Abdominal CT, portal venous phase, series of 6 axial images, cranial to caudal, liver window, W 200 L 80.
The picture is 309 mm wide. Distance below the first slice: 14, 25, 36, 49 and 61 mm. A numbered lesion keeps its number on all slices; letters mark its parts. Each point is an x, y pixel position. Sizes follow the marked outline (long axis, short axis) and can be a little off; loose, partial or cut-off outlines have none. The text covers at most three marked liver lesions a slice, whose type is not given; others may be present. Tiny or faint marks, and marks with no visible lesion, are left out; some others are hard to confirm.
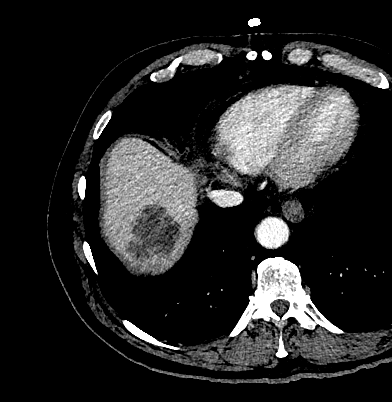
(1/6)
(1) There is a round hypoattenuating lesion in the right liver lobe, measuring about 46 x 39 mm. It measures about 40 HU against about 100 HU in the liver around it. Its margin is well defined.
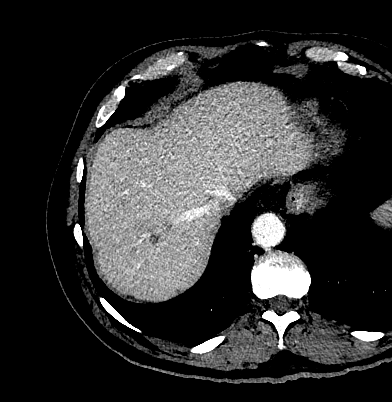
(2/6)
(1) There is a hypoattenuating, poorly enhancing lesion in the right liver lobe. It is larger on the slices above. Its attenuation is about 50 HU; the adjacent liver is about 105 HU. Position: (154, 238).
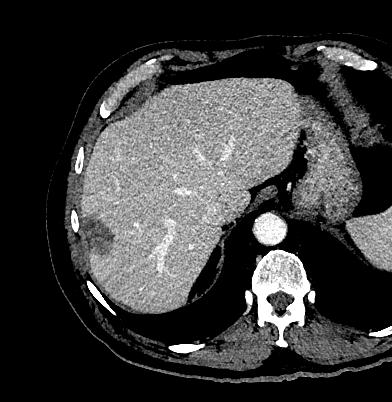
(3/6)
(2) There is a poorly enhancing, hypoattenuating mass in the right lobe. This slice passes near its upper end. It measures about 55 HU against about 105 HU in the liver around it. Position: (97, 238).
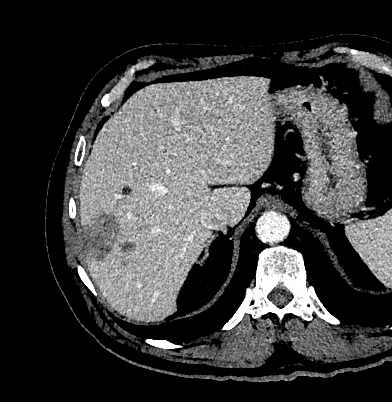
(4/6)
This slice shows two marked liver lesions. (2) Lobulated hypoattenuating lesion, 44 x 38 mm overall, in the right hepatic lobe, at (98, 238). (3) Hypoattenuating lesion, 7 mm, in the right liver lobe, at (126, 190). At this size, lesion 3 is too small to characterize. Lesion 2 measures about 70 HU against about 110 HU in the liver around it. It may consist of adjoining lesions.
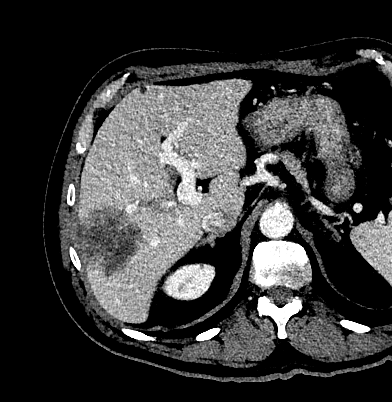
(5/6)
Two focal liver lesions are marked on this slice. (2) Rounded poorly enhancing, hypoattenuating lesion, 55 x 52 mm, in the right liver lobe, at (106, 237). (4) 6 mm hypoattenuating focal lesion in the right lobe, anteriorly, at (142, 89). At this size, lesion 4 is too small to characterize. Lesion 2's attenuation is about 50 HU; the adjacent liver is about 110 HU.
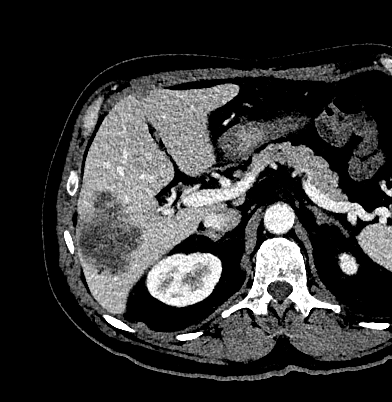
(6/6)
(2) This slice shows a hypoattenuating, poorly enhancing mass lesion in the right hepatic lobe, about 67 x 52 mm. It is hypoattenuating to the liver parenchyma by about 65 HU (50 versus 115 HU).
IMPRESSION: These slices show four marked liver lesions in the right lobe. The largest spans 53 mm transverse, 68 mm anteroposterior and 66 mm craniocaudal, volume about 90 mL.